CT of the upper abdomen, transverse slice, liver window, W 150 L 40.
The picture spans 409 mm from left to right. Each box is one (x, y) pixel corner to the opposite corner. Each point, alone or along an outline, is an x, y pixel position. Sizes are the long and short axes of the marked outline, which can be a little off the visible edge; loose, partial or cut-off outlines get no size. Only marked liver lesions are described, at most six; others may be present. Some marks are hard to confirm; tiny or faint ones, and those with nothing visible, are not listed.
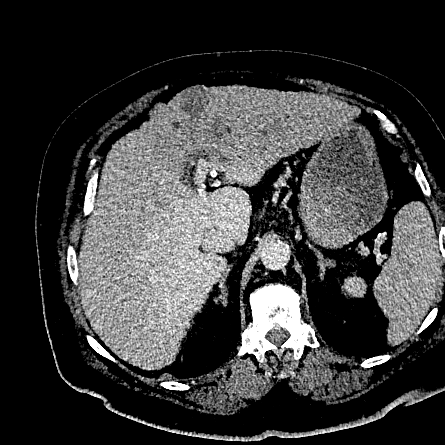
Description: Two focal liver lesions are marked on this slice. (1) 29 by 26 mm rounded lesion in the liver, subcapsular, within (180, 87) to (208, 116). (2) 6 mm lesion in the liver, within (173, 122) to (179, 127). Lesion 2 is too small to characterize.
Conclusion: Two liver lesions, the largest 2.9 cm on this slice.